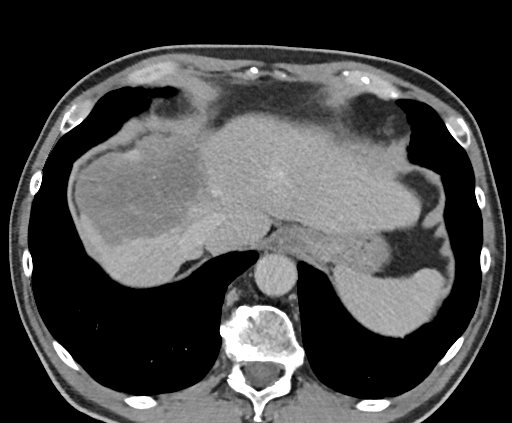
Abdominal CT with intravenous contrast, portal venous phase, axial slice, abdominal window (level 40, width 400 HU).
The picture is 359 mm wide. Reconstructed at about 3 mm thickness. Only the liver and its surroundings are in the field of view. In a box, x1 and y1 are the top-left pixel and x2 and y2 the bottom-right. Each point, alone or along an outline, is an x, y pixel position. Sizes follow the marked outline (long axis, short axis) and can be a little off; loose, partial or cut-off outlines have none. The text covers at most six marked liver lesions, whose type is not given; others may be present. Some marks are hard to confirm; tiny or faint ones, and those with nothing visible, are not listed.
On this image: There is a hypoattenuating, poorly enhancing lesion mainly in the right lobe, measuring about 9.6 x 7.2 cm. It measures about 50 HU against about 90 HU in the liver around it. Its bounding box is x1=78 y1=134 x2=206 y2=245.
IMPRESSION: Hypoattenuating, poorly enhancing lesion mainly in the right lobe, up to 9.6 cm here.